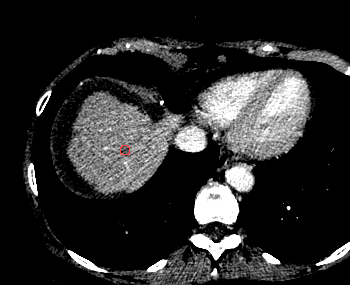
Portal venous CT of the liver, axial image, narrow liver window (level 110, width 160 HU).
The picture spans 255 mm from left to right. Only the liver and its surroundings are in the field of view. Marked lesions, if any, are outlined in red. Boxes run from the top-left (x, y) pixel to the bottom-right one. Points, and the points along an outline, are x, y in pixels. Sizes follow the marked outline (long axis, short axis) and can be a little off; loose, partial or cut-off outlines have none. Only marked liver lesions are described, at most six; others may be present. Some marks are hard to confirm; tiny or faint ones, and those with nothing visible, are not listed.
FINDINGS: A hypoattenuating lesion is seen in the right lobe; it measures about 6 mm on this slice. At this size it is too small to characterize.
Impression: Hypoattenuating lesion, 6 mm, in the right lobe.